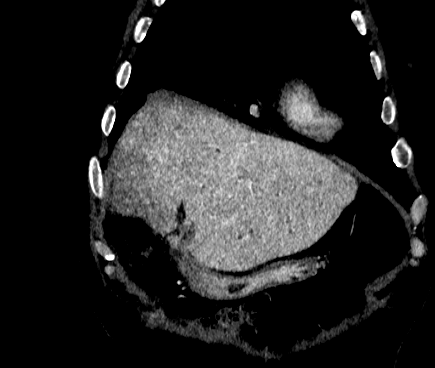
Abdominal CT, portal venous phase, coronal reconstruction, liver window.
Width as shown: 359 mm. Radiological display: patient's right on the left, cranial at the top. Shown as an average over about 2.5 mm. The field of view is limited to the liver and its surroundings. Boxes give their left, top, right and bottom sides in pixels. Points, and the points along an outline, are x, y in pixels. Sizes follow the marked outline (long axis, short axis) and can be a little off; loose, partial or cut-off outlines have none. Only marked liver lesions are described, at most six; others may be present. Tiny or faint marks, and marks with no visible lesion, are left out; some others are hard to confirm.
{"findings": "There is a hypoattenuating focal lesion in the liver.", "appearance": "Its attenuation is about 65 HU; the adjacent liver is about 110 HU.", "position": "It lies at (186, 233).", "impression": "Hypoattenuating focal lesion in the liver."}